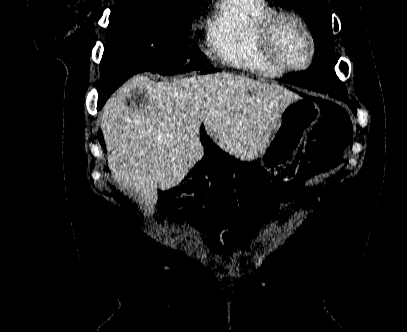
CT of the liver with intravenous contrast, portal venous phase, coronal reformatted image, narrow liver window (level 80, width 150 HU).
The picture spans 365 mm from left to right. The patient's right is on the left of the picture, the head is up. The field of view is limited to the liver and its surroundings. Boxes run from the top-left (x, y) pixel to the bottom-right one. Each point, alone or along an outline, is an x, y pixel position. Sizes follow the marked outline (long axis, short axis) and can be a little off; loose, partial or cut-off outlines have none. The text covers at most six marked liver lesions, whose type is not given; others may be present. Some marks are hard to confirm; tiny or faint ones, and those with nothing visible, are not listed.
- Findings: A poorly enhancing, hypoattenuating focal lesion is seen in the liver; it measures about 22 x 19 mm on this plane.
- Appearance: It is hypoattenuating to the liver parenchyma by about 35 HU (60 versus 95 HU).
- Position: Its edge follows 134,88 142,88 143,90 146,91 147,95 146,105 140,107 126,105 125,99.
- Impression: Poorly enhancing, hypoattenuating focal lesion in the liver, 2.2 cm on this plane.